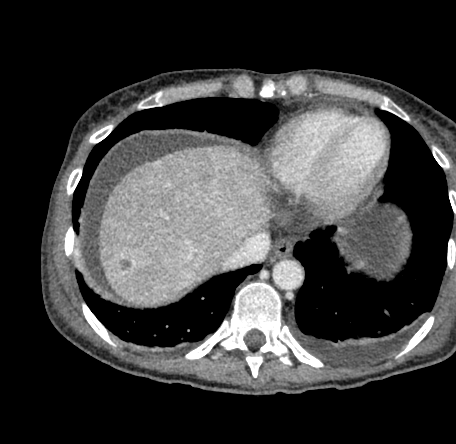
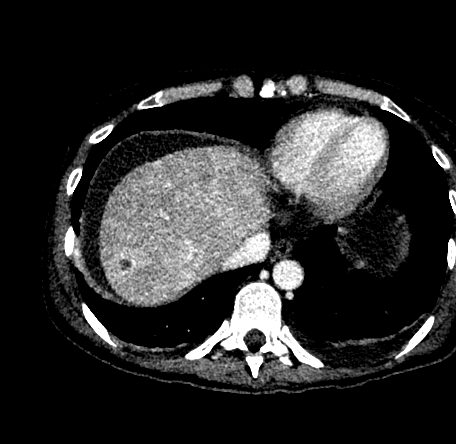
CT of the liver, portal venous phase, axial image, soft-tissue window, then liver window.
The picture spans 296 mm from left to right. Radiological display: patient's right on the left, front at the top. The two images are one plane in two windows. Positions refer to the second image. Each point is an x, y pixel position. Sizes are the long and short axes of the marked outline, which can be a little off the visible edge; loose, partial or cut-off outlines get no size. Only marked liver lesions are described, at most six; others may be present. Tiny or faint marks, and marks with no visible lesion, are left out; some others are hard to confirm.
On this image: A hypoattenuating lesion is seen in the right lobe; it measures about 7 mm on this slice. At this size it is too small to characterize. Location on the image: (125, 264).
IMPRESSION: Hypoattenuating lesion in the right lobe, 7 mm on this slice.